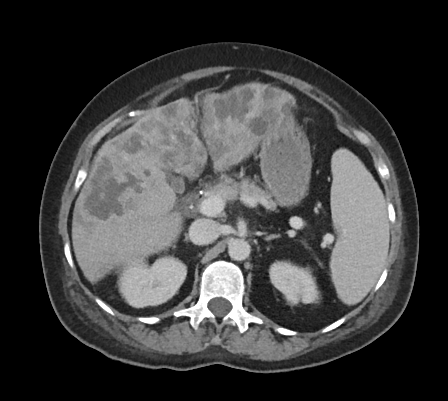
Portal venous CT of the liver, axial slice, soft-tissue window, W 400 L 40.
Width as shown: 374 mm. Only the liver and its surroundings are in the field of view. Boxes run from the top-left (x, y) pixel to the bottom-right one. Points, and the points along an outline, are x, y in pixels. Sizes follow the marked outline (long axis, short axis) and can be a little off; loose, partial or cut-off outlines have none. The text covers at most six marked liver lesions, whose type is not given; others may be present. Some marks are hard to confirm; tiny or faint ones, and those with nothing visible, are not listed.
On this image: There are seven marked areas on this slice; they are parts of four liver lesions. (1a) Large lobulated hypoattenuating part in the left hepatic lobe, subcapsular, at (268, 111). (1b) Lobulated hypoattenuating part mainly in the left lobe, 59 by 50 mm overall, within (141, 101) to (204, 167). (2) Hypoattenuating mass lesion in the right hepatic lobe, at (107, 194). (1c) Ovoid hypoattenuating, poorly enhancing part, 23 by 16 mm, in the liver, within (119, 133) to (144, 154). (1d) Hypoattenuating part in the left lobe, at (217, 146). (3) Hypoattenuating lesion in the right hepatic lobe, at (85, 223). Part 1a's attenuation is about 40 HU; the adjacent liver is about 90 HU. It is partially enhancing, ranging from about 15 to 80 HU. It may consist of adjoining lesions.
Summary: Multiple liver lesions in both lobes. All are hypoattenuating to the liver.